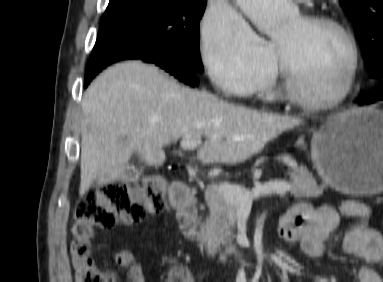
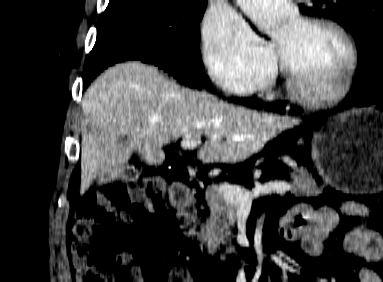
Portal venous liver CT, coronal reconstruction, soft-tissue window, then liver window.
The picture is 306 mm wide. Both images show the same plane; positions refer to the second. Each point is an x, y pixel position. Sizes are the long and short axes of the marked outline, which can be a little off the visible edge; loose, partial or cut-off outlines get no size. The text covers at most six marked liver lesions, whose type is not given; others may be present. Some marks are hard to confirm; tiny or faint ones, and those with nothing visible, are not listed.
Two marked liver lesions are seen on this plane. (1) Hypoattenuating lesion, 12 by 10 mm, in the right liver lobe, at (126, 139). (2) Faintly hypoattenuating lesion, in the right lobe, at (90, 127). This plane passes near its edge. Lesion 1 measures about 65 HU against about 95 HU in the liver around it.